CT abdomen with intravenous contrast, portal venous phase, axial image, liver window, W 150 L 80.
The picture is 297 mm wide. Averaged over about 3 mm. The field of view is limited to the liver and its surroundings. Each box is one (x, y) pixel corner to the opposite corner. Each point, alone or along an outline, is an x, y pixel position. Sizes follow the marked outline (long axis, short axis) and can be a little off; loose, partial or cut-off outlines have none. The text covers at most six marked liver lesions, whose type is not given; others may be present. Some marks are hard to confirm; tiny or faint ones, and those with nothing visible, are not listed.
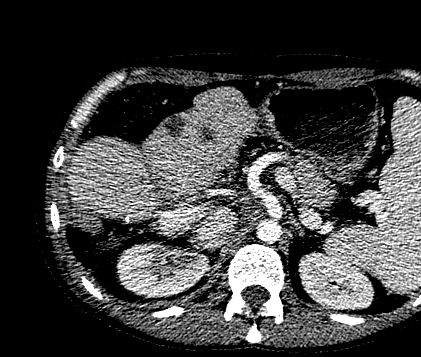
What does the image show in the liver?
Two marked liver lesions are seen on this slice. (1) Poorly enhancing, hypoattenuating lesion, 1.5 x 1.4 cm, in the liver, abutting the liver capsule, within (164, 116) to (184, 136). (2) Poorly enhancing, hypoattenuating lesion, in the liver, at (206, 135).
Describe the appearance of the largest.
Lesion 1 is hypoattenuating to the liver parenchyma by about 45 HU (40 versus 85 HU).